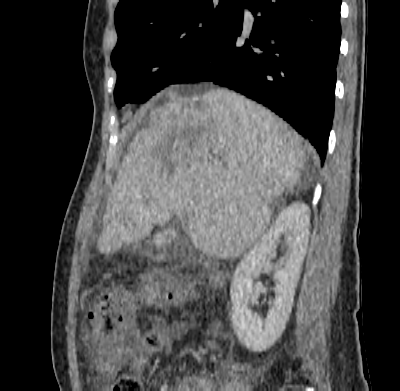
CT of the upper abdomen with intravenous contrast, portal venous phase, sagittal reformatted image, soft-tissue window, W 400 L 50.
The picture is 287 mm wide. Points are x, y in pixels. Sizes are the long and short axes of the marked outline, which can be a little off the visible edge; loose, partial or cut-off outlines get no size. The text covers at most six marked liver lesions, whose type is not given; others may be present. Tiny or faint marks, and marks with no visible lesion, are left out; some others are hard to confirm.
FINDINGS: Large hypoattenuating lesion in the liver. It measures about 65 HU against about 90 HU in the liver around it. It enhances only in part, measuring from about 35 to 95 HU. It lies at (189, 132).
Impression: Large hypoattenuating lesion in the liver.